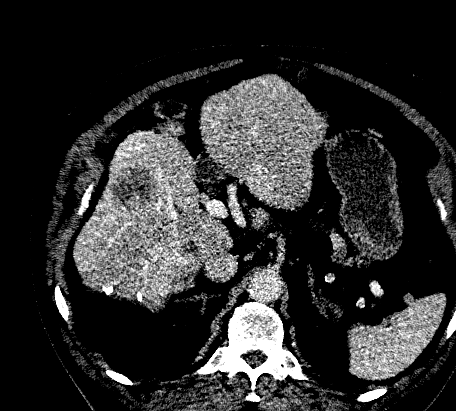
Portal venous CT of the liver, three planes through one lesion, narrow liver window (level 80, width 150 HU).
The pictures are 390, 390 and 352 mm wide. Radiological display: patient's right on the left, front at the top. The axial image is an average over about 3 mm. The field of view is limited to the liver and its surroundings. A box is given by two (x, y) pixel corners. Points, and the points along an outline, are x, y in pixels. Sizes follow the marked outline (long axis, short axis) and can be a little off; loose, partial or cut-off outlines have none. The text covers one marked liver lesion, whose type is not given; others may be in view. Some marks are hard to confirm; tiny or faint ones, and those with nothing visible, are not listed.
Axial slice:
Round poorly enhancing, hypoattenuating mass lesion mostly in the right hepatic lobe, about 41 x 35 mm. It is hypoattenuating to the liver parenchyma by about 45 HU (55 versus 100 HU). It lies within (110, 167)-(154, 209).
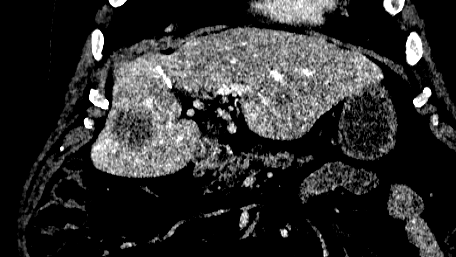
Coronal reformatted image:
38 x 36 mm. Position: (111, 109)-(154, 150).
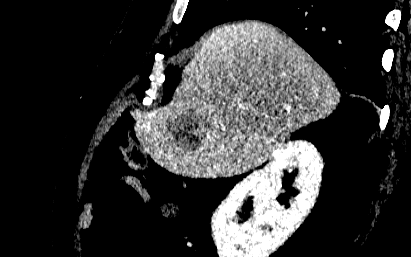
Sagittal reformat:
39 x 37 mm. Position: (166, 109)-(209, 150).
Conclusion: The lesion spans 39 mm transverse, 38 mm anteroposterior and 36 mm craniocaudal, volume about 25 mL.